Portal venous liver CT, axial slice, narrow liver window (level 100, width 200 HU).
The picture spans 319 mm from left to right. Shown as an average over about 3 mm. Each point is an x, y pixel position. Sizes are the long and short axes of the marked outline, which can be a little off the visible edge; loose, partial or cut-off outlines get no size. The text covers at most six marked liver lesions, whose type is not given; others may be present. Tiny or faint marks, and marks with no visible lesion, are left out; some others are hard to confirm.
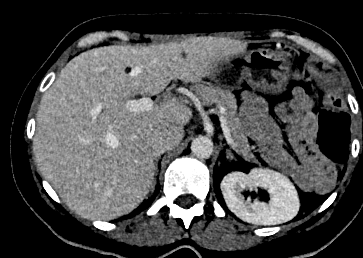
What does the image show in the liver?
A hypoattenuating lesion is seen in the liver; it measures about 6 mm on this slice. It is too small to characterize.
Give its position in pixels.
Position: (127, 69).